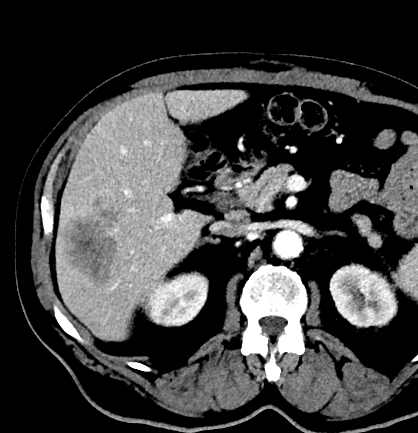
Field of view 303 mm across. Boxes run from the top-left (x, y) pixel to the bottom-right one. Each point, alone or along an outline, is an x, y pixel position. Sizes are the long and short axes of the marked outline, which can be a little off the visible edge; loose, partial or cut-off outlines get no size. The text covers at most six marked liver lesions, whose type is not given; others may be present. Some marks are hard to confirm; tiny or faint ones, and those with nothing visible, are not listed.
Liver CT, transverse slice, narrow liver window (level 60, width 180 HU).
FINDINGS: There is a hypoattenuating lesion in the right liver lobe, measuring about 62 by 40 mm. It is hypoattenuating to the liver parenchyma by about 30 HU (60 versus 90 HU). Its outline runs through 98,199 112,208 117,214 115,222 108,230 108,233 117,244 117,252 111,266 111,277 109,281 104,284 94,283 71,265 63,254 62,232 64,227 72,219 84,217 91,214 95,210 94,202.
Impression: Hypoattenuating lesion in the right liver lobe, up to 6.2 cm here.